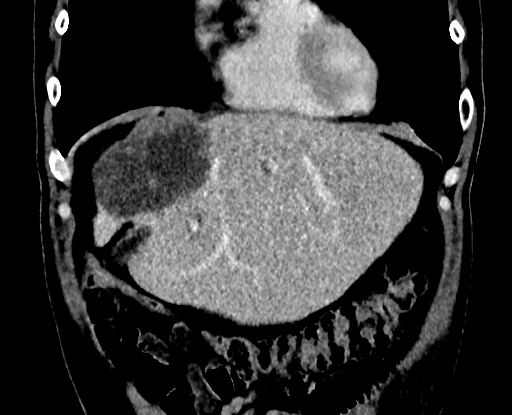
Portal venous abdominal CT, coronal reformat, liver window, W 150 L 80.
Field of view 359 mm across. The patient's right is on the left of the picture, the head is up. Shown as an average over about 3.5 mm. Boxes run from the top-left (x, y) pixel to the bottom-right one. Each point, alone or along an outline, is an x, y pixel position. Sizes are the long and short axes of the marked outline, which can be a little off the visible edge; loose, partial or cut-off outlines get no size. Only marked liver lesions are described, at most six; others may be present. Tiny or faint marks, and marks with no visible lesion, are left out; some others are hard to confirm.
Findings: Oval poorly enhancing, hypoattenuating mass in the liver, about 90 x 59 mm. It is hypoattenuating to the liver parenchyma by about 55 HU (40 versus 95 HU). Its bounding box is (93, 113) to (209, 217).
Impression: Oval poorly enhancing, hypoattenuating mass in the liver, 9.0 cm on this plane.